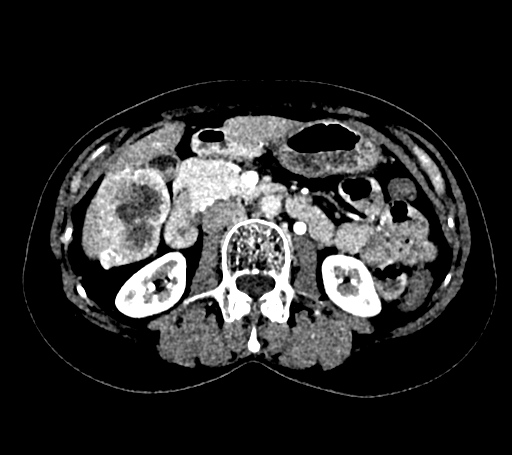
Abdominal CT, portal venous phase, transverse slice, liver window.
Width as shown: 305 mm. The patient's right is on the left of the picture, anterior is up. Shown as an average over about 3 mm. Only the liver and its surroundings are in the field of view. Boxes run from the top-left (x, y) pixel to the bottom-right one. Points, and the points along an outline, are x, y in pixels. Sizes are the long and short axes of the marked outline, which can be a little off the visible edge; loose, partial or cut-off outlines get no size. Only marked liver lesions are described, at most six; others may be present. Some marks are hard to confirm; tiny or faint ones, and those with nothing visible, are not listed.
A heterogeneously enhancing mass lesion is seen in the right liver lobe; it measures about 5.2 x 4.0 cm on this slice. It is partially enhancing, ranging from about 30 to 140 HU. Its edge follows 130,168 142,169 153,176 162,184 166,194 166,210 159,224 155,240 152,246 144,252 124,252 120,248 118,241 112,238 105,230 100,213 100,198 108,181 120,171.